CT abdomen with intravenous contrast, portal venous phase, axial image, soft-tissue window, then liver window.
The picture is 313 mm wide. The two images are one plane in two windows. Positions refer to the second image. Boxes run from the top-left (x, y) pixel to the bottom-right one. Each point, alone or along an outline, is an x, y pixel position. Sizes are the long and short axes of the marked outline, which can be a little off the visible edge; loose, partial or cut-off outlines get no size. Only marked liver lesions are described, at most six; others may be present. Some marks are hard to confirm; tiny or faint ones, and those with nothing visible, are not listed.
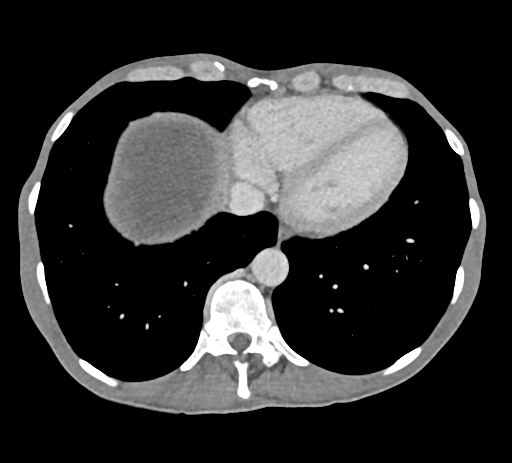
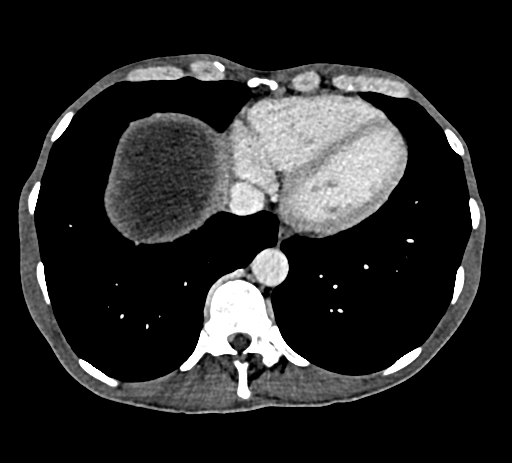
{"findings": "A large hypoattenuating lesion is seen in the liver. This slice passes near its upper end.", "appearance": "Its attenuation is about 35 HU; the adjacent liver is about 135 HU. It is heterogeneous, ranging from about 10 to 90 HU.", "position": "It lies at (170, 169).", "impression": "Large hypoattenuating lesion in the liver on this slice."}